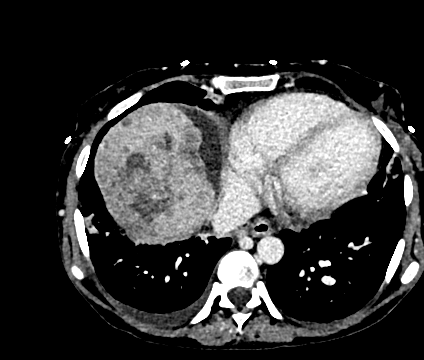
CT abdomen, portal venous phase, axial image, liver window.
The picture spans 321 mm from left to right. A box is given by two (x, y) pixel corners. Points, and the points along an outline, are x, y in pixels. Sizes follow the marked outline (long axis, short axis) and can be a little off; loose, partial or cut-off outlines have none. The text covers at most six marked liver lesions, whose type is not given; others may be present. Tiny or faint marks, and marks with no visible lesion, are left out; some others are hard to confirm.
Findings: This slice shows at least two marked liver lesions. (1) Large hypoattenuating mass mainly in the right lobe, at (137, 197). (2) 7 mm hypoattenuating lesion in the right liver lobe, anteriorly, subcapsular, within (122, 119)-(130, 126). Lesion 2 is too small to characterize. Lesion 1 measures about 70 HU against about 95 HU in the liver around it. It is partially enhancing, ranging from about 35 to 95 HU. It could be a cluster of lesions or two adjacent lesions that have merged.
Summary: Multiple liver lesions in the right lobe.